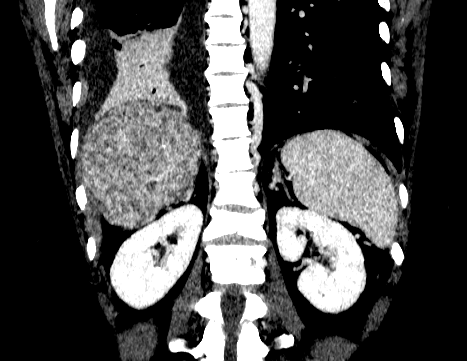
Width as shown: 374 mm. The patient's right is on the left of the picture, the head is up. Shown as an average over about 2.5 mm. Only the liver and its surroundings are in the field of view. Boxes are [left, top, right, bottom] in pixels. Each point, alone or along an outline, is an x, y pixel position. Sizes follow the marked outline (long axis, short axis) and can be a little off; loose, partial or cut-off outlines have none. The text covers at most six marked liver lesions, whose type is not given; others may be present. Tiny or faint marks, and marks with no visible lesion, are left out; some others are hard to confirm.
Liver CT, portal venous phase, coronal reconstruction, liver window, W 160 L 90.
Findings: This plane shows at least two marked areas that join into one lesion outside it. (1a) Large lobulated part with heterogeneous enhancement in the right hepatic lobe, at (155, 134). (1b) 7 mm hypoattenuating part in the right hepatic lobe, outline 152,181 155,182 155,184 153,188 149,188 147,185 149,182. Part 1a may consist of adjoining lesions.